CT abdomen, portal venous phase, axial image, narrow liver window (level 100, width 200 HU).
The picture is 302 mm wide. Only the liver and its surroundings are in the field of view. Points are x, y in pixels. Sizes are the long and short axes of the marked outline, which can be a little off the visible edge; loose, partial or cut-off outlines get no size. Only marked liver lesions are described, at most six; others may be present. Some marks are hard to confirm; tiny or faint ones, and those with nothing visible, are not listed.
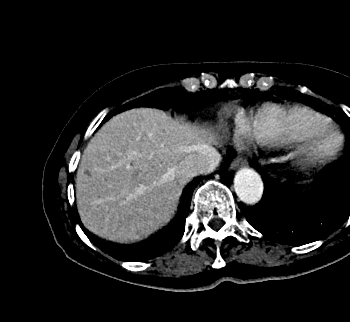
On this image: There is a hypoattenuating lesion in the right liver lobe, measuring about 6 mm. At this size it is too small to characterize. Position: (87, 172).
IMPRESSION: Hypoattenuating lesion in the right liver lobe, 6 mm on this slice.